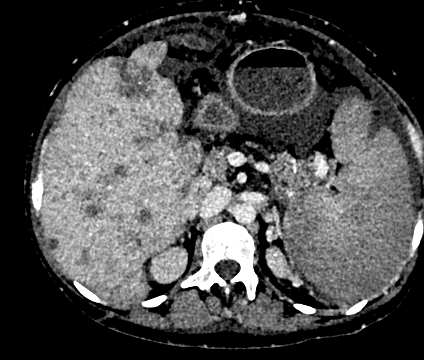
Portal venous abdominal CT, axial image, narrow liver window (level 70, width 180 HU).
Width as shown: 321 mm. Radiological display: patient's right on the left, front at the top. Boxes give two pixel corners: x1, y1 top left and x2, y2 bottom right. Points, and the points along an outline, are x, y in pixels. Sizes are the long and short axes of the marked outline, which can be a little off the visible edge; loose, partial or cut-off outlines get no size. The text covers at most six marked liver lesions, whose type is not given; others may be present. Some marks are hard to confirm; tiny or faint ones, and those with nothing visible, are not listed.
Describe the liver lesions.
There are eight marked areas on this slice; they are parts of six liver lesions. (1a) Hypoattenuating, poorly enhancing part, in the liver, at (135, 80). This slice passes near its lower end. (1b) Hypoattenuating part, in the right liver lobe, at (93, 202). It is larger on the slices above. (2) Hypoattenuating focal lesion, in the liver, at (153, 130). (1c) Hypoattenuating part in the right hepatic lobe, at (120, 170). It is larger on the slices above. (3) Hypoattenuating, poorly enhancing lesion, 13 x 13 mm, in the right hepatic lobe, outline 143,208 148,209 153,215 152,221 146,224 139,222 137,218 140,210. (4) Hypoattenuating lesion, 12 x 10 mm, in the right hepatic lobe, toward the back, outline 50,238 56,239 58,243 54,249 47,250 44,248 43,243 45,240.
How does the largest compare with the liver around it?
Part 1a measures about 55 HU against about 95 HU in the liver around it.